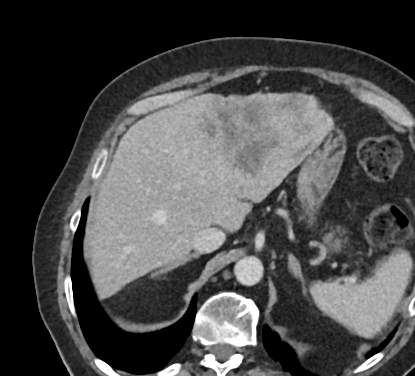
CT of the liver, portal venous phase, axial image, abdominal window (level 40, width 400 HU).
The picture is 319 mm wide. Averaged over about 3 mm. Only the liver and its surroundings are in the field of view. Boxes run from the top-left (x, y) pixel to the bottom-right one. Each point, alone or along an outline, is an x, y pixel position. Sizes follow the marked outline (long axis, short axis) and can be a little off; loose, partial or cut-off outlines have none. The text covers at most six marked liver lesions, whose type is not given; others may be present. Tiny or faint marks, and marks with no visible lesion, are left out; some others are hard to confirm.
Description: There is a large lobulated hypoattenuating lesion in the left hepatic lobe. Its attenuation is about 65 HU; the adjacent liver is about 100 HU. It enhances only in part, measuring from about 30 to 90 HU. It may consist of adjoining lesions. Location on the image: (243, 129).
Impression: Large lobulated hypoattenuating lesion in the left hepatic lobe on this slice.